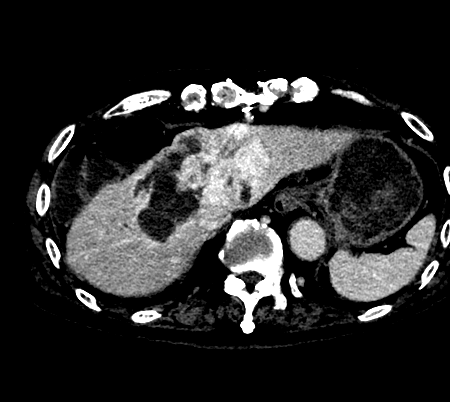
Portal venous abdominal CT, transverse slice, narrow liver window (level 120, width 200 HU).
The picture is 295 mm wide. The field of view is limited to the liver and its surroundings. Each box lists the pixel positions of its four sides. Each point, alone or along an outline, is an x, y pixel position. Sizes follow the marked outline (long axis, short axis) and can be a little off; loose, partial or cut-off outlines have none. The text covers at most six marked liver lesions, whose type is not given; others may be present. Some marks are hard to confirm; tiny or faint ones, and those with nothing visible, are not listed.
On this image: There is a lesion with heterogeneous contrast enhancement in the liver, measuring about 96 x 61 mm overall. It enhances only in part, measuring from about 25 to 200 HU. It may consist of adjoining lesions. Location on the image: left=138, top=124, right=267, bottom=240.
Impression: Lesion with heterogeneous contrast enhancement in the liver, 9.6 cm on this slice.